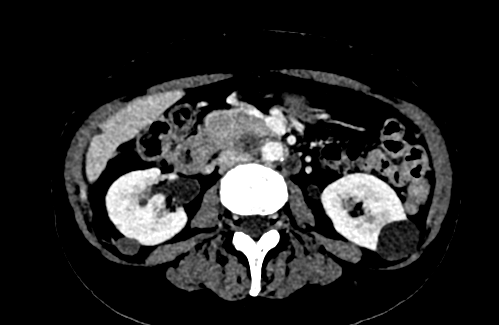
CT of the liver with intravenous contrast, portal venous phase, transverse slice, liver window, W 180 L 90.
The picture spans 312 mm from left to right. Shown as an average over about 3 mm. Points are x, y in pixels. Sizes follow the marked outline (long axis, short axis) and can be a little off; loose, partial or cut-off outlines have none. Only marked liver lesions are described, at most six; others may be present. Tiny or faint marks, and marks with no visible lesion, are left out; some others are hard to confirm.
Description: This slice shows a hypoattenuating lesion in the right liver lobe, about 5 mm. Position: (98, 131).
Impression: Hypoattenuating lesion in the right liver lobe, up to 5 mm here.